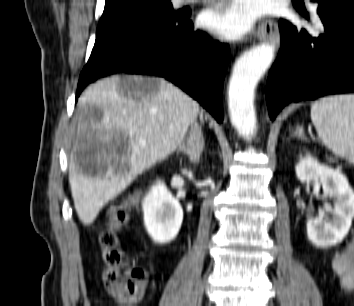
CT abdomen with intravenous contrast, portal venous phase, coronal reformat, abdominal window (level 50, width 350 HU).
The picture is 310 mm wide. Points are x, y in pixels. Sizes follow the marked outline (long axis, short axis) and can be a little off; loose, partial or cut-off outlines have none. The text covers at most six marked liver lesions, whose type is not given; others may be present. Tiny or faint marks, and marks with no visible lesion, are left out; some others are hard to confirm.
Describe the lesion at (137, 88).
Ovoid hypoattenuating mass lesion in the right lobe, about 40 by 28 mm. Its attenuation is about 35 HU; the adjacent liver is about 110 HU. It enhances only in part, measuring from about 10 to 75 HU.
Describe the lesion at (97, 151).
Hypoattenuating mass in the right liver lobe, about 74 by 57 mm. It is hypoattenuating to the liver parenchyma by about 80 HU (45 versus 125 HU). It enhances only in part, measuring from about 15 to 80 HU.